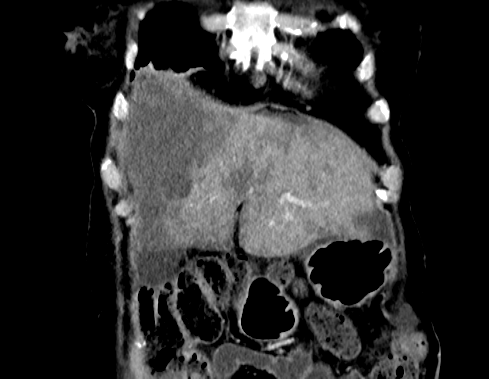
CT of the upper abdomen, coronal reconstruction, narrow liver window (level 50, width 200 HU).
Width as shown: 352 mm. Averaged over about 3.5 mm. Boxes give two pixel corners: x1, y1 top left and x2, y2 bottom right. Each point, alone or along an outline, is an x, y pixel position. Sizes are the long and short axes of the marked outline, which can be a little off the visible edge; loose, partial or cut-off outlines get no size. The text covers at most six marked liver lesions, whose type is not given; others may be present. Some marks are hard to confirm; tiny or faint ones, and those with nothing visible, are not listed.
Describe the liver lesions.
This plane shows at least four marked liver lesions. (1) Large hypoattenuating lesion, in the liver, at (172, 133). (2) Large lesion, in the left liver lobe, at (239, 178). (3) Hypoattenuating lesion, in the left liver lobe, at (365, 221). (4) Hypoattenuating lesion in the left lobe, at (312, 227).
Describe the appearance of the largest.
Lesion 1 is hypoattenuating to the liver parenchyma by about 25 HU (30 versus 55 HU). Its outline is notched, as when neighboring lesions touch.